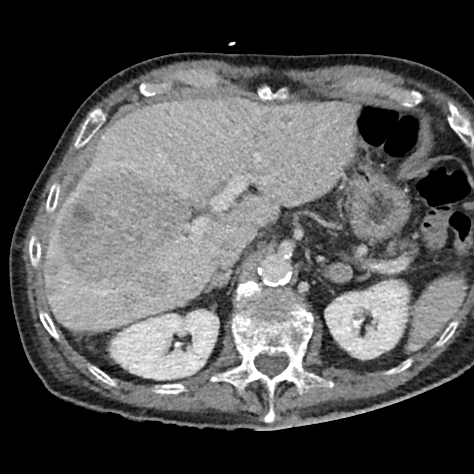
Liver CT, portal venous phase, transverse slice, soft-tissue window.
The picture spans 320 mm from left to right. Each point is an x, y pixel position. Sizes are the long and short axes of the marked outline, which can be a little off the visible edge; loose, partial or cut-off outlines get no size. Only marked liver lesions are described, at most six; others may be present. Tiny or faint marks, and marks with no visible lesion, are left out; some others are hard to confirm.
On this image: Lobulated hypoattenuating mass in the right liver lobe, about 9.1 x 8.7 cm overall. Its attenuation is about 95 HU; the adjacent liver is about 125 HU. It may consist of adjoining lesions.
Impression: Lobulated hypoattenuating mass in the right liver lobe, 9.1 cm on this slice.